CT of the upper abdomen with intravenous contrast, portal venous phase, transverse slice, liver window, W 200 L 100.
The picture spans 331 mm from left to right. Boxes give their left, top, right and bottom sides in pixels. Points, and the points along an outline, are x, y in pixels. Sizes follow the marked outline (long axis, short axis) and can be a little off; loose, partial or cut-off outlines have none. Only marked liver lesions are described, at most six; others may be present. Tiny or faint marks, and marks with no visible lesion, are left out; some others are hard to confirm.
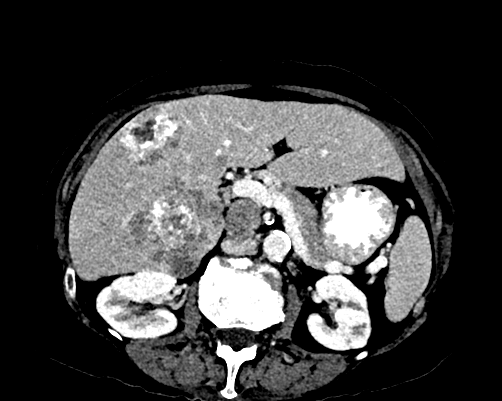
Findings: This slice shows two marked areas that join into one lesion outside it. (1a) Part with heterogeneous contrast enhancement, 64 x 61 mm, in the liver, subcapsular, within left=130, top=180, right=221, bottom=276. (1b) Ovoid heterogeneously enhancing part, 39 x 30 mm, in the liver, within left=122, top=111, right=175, bottom=161. Part 1a ranges from about 70 to 165 HU.